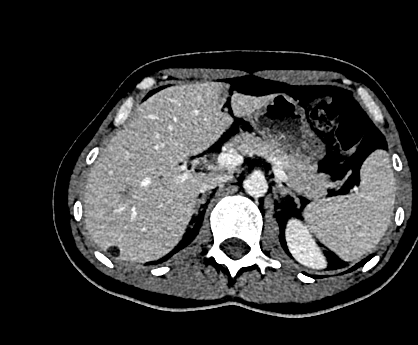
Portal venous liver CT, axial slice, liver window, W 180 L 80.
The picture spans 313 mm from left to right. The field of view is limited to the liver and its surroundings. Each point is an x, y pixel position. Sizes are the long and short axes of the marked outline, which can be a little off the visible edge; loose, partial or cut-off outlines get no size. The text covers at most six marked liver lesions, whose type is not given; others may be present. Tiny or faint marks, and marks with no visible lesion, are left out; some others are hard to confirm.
{"findings": "Two focal liver lesions are marked on this slice. (1) Round hypoattenuating lesion, 10 by 10 mm, in the right hepatic lobe, at (126, 193). (2) Rounded hypoattenuating lesion, 10 by 9 mm, in the right hepatic lobe, posteriorly, at (113, 252).", "appearance": "Lesion 1's attenuation is about 70 HU; the adjacent liver is about 100 HU.", "impression": "Two liver lesions in the right lobe, the largest 1.0 cm on this slice."}